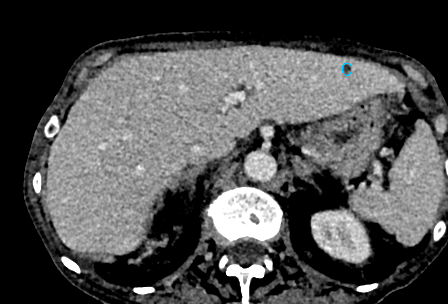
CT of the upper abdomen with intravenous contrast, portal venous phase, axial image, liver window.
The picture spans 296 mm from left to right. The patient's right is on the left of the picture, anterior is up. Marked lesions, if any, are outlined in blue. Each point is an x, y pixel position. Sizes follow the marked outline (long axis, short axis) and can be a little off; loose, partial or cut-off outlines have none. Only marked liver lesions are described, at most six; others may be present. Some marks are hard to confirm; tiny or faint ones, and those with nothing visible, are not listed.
Description: Hypoattenuating focal lesion in the left liver lobe, about 7 mm. It is too small to characterize.
IMPRESSION: Hypoattenuating focal lesion in the left liver lobe, 7 mm on this slice.